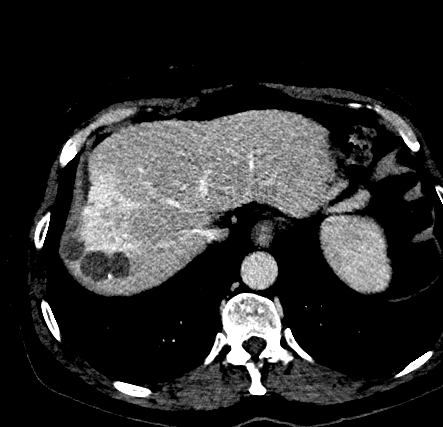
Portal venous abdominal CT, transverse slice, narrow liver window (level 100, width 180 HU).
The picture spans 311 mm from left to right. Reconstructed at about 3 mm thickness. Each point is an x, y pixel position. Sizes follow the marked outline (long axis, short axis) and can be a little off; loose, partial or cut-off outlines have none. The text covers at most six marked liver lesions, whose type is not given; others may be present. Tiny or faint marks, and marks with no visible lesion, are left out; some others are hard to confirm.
- Findings: This slice shows a lobulated poorly enhancing, hypoattenuating mass lesion in the right hepatic lobe, about 52 x 22 mm overall.
- Appearance: It is hypoattenuating to the liver parenchyma by about 60 HU (55 versus 115 HU). It may consist of adjoining lesions. It is well defined.
- Impression: Lobulated poorly enhancing, hypoattenuating mass lesion, 5.2 cm, in the right hepatic lobe.